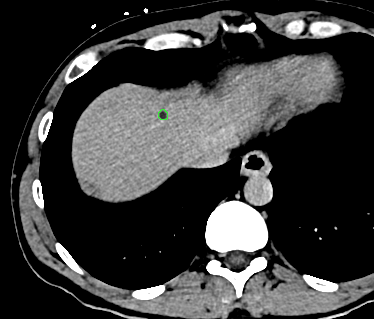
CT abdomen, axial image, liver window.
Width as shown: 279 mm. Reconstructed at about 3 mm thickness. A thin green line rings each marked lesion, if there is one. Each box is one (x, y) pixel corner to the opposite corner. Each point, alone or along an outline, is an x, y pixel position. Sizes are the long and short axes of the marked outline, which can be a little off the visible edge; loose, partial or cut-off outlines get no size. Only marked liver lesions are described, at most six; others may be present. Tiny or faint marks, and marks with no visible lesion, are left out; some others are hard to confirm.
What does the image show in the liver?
A hypoattenuating lesion is seen in the liver; it measures about 7 mm on this slice. At this size it is too small to characterize.